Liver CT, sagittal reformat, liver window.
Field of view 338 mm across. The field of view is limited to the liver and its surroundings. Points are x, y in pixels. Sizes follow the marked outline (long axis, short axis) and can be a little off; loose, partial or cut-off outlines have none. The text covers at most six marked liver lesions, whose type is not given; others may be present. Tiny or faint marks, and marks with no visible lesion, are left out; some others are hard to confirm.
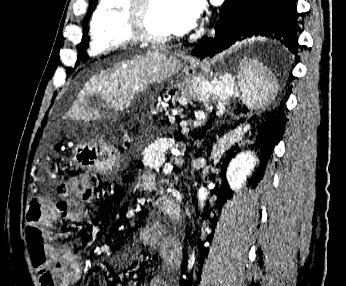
{"findings": "This plane shows an oval hypoattenuating lesion in the left lobe, about 28 by 17 mm.", "appearance": "It measures about 25 HU against about 65 HU in the liver around it.", "impression": "Oval hypoattenuating lesion, 2.8 cm, in the left lobe."}